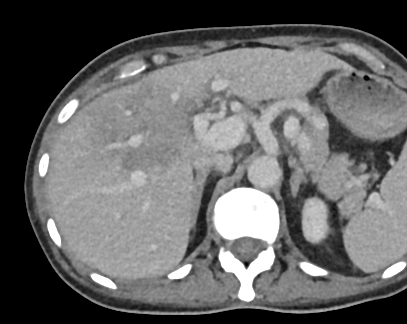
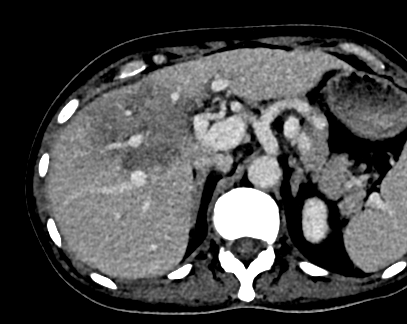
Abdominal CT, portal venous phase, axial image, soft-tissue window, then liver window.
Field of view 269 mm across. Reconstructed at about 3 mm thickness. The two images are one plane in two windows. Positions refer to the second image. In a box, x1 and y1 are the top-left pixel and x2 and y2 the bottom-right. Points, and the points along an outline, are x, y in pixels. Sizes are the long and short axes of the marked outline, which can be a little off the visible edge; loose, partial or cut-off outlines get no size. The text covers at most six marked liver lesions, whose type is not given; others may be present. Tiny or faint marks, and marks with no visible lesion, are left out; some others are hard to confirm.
{"findings": "A hypoattenuating mass lesion is seen mostly in the right hepatic lobe; it measures about 74 by 55 mm on this slice.", "appearance": "It measures about 75 HU against about 95 HU in the liver around it.", "position": "Its edge follows 147,83 170,87 171,95 174,99 191,99 194,101 194,107 186,121 180,154 174,160 164,166 158,165 147,169 128,171 116,159 109,156 104,149 91,142 87,110 95,104 119,101.", "impression": "Hypoattenuating mass lesion mostly in the right hepatic lobe, 7.4 cm on this slice."}